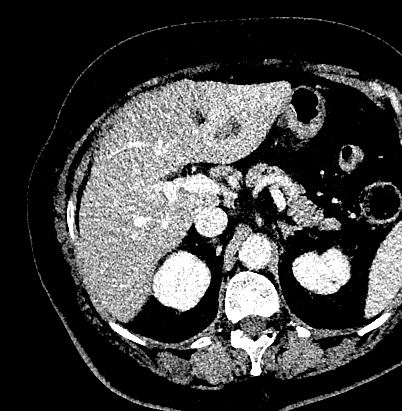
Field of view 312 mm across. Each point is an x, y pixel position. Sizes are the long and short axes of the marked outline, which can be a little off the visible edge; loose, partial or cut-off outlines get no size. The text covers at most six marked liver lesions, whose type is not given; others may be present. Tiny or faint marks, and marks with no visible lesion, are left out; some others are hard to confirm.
CT of the upper abdomen, axial image, liver window, W 160 L 40.
- Findings: This slice shows a hypoattenuating lesion in the left hepatic lobe, about 23 x 17 mm.
- Appearance: It is hypoattenuating to the liver parenchyma by about 35 HU (45 versus 80 HU).
- Impression: Hypoattenuating lesion in the left hepatic lobe, up to 2.3 cm here.